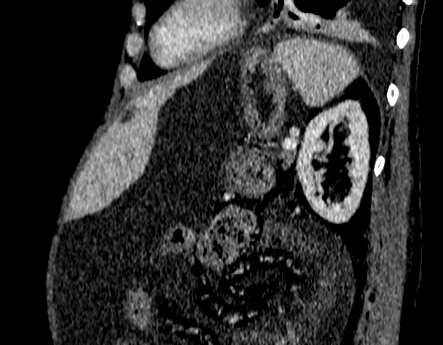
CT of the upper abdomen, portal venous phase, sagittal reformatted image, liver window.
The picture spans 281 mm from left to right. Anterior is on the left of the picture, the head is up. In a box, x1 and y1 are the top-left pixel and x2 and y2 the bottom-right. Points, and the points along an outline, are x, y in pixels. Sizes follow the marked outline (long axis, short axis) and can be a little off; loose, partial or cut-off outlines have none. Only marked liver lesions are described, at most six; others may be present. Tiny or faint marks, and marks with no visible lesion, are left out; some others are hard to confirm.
FINDINGS: An ovoid hypoattenuating lesion is seen in the left hepatic lobe; it measures about 11 x 7 mm on this plane. It measures about 35 HU against about 110 HU in the liver around it. It lies within x1=120 y1=109 x2=132 y2=122.
IMPRESSION: Ovoid hypoattenuating lesion, 1.1 cm, in the left hepatic lobe.